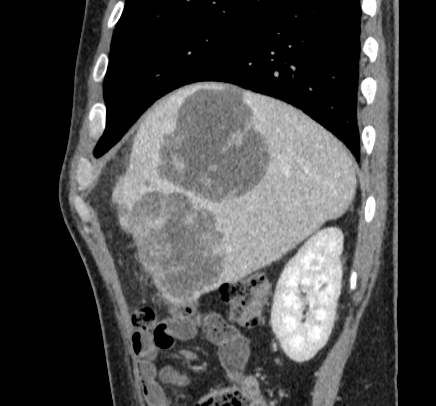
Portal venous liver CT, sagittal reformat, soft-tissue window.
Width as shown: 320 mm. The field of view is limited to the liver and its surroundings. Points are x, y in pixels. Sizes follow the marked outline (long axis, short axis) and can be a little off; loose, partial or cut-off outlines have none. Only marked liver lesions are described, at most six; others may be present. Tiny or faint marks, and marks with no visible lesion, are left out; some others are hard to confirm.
On this image: One marked liver lesion appears as two separate parts on this plane. (1a) Hypoattenuating part, 86 x 79 mm, in the right hepatic lobe, at (212, 149). (1b) Hypoattenuating part, 85 x 60 mm, mainly in the right lobe, at (180, 242). Part 1a measures about 30 HU against about 125 HU in the liver around it. It is partially enhancing, ranging from about 10 to 70 HU. It is well circumscribed.